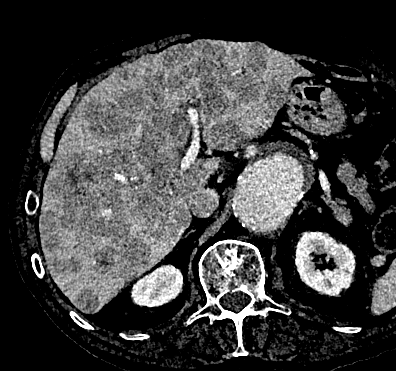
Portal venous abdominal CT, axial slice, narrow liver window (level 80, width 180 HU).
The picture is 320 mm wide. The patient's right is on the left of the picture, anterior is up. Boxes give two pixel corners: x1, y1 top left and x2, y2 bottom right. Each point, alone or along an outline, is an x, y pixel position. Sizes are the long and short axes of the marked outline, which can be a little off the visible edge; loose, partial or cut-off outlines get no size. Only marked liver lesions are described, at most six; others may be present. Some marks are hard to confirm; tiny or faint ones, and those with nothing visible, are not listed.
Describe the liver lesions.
This slice shows at least six marked areas that join into one lesion outside it. (1a) Large hypoattenuating part in the liver, at (216, 71). (1b) Large hypoattenuating part in the right liver lobe, at (121, 250). (1c) Hypoattenuating part, 2.6 x 2.0 cm, in the left lobe, within x1=211 y1=122 x2=242 y2=145. (1d) Rounded hypoattenuating part, 2.1 x 1.8 cm, in the right liver lobe, posteriorly, abutting the liver capsule, within x1=76 y1=290 x2=100 y2=312. (1e) Hypoattenuating part, in the right liver lobe, toward the back, at (58, 266). (1f) 1.6 x 1.3 cm faintly hypoattenuating part in the liver, within x1=116 y1=65 x2=134 y2=80.
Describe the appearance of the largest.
Part 1a is hypoattenuating to the liver parenchyma by about 20 HU (70 versus 90 HU). It could be a cluster of lesions or two adjacent lesions that have merged.